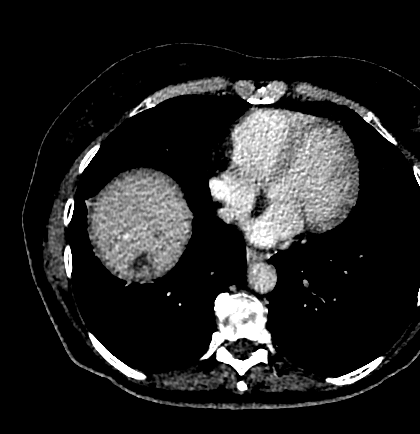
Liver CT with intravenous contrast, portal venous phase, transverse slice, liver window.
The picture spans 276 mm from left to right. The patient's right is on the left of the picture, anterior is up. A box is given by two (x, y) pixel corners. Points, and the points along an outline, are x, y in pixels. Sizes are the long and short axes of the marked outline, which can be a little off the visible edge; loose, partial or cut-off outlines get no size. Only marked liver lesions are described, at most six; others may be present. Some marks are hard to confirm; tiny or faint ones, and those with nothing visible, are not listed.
{"findings": "Poorly enhancing, hypoattenuating lesion in the right hepatic lobe, about 1.6 x 1.3 cm.", "appearance": "Its attenuation is about 40 HU; the adjacent liver is about 105 HU.", "position": "(140, 253) (146, 253) (151, 257) (154, 264) (153, 270) (144, 272) (137, 271) (131, 267) (133, 259).", "impression": "Poorly enhancing, hypoattenuating lesion in the right hepatic lobe, 1.6 cm on this slice."}